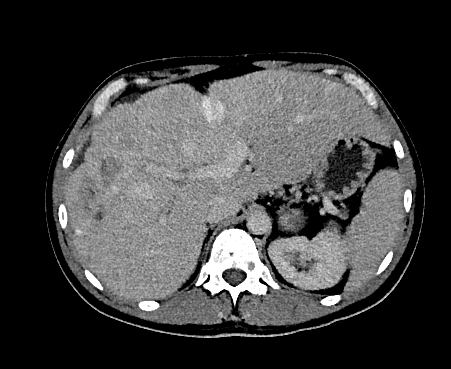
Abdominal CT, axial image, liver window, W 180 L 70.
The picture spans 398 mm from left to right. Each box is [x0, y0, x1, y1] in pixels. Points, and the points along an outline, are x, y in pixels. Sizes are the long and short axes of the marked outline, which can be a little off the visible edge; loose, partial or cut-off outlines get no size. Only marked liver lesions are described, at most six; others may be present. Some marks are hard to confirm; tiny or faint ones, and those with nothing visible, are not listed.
Findings: At least two marked liver lesions are seen on this slice. (1) Large nearly isoattenuating lesion in the right lobe, at (101, 178). This slice passes near its lower end. (2) Hyperattenuating lesion, in the left lobe, at (212, 111). Lesion 1 measures about 75 HU against about 80 HU in the liver around it.
Summary: Multiple liver lesions in both lobes.